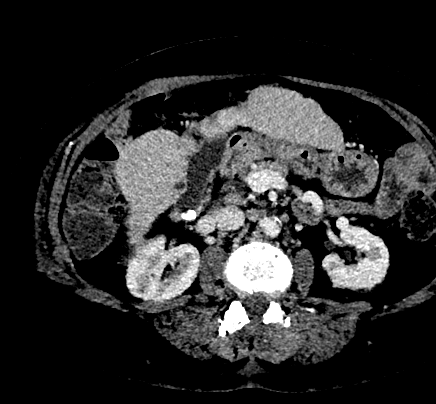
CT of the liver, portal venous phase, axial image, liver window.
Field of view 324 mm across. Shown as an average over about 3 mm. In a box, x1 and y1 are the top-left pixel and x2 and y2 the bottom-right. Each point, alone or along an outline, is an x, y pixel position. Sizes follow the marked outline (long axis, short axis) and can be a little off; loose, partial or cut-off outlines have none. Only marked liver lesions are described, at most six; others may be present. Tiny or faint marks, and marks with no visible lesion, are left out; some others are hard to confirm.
This slice shows a hypoattenuating focal lesion in the liver, about 7 mm. It is too small to characterize. Location on the image: x1=175 y1=182 x2=184 y2=189.